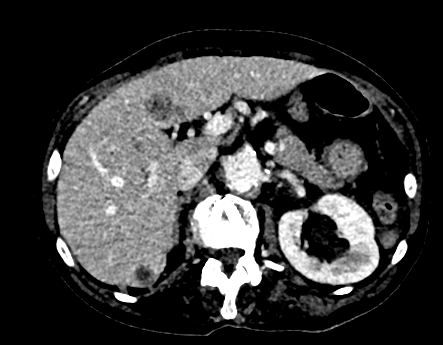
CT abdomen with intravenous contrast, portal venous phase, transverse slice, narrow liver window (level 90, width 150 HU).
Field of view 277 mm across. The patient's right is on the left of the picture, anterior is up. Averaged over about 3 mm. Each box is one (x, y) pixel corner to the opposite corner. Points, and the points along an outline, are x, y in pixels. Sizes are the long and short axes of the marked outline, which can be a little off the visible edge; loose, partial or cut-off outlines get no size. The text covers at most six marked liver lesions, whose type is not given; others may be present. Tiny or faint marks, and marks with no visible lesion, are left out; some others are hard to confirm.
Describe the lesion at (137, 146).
Hypoattenuating lesion in the right liver lobe. It is larger on the slices below.
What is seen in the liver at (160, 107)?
Ovoid hypoattenuating lesion in the liver, about 22 by 16 mm. It is hypoattenuating to the liver parenchyma by about 35 HU (70 versus 105 HU).
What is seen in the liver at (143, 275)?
Round hypoattenuating, poorly enhancing focal lesion in the right hepatic lobe, toward the back, about 12 by 11 mm. It is hypoattenuating to the liver parenchyma by about 60 HU (45 versus 105 HU). It is well circumscribed.